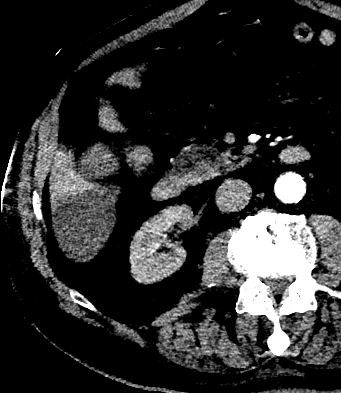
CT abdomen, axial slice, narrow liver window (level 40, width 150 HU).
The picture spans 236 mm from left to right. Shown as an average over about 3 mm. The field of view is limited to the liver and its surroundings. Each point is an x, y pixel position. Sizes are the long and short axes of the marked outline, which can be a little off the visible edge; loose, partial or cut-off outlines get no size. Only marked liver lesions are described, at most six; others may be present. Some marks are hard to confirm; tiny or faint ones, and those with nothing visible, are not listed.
{"findings": "Oval hypoattenuating lesion in the right liver lobe, about 52 by 40 mm.", "appearance": "Its attenuation is about 15 HU; the adjacent liver is about 55 HU.", "impression": "Oval hypoattenuating lesion in the right liver lobe, up to 5.2 cm here."}